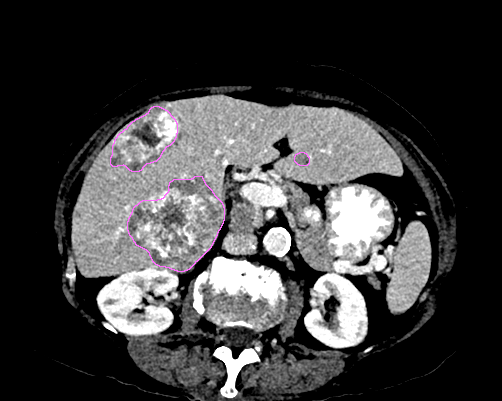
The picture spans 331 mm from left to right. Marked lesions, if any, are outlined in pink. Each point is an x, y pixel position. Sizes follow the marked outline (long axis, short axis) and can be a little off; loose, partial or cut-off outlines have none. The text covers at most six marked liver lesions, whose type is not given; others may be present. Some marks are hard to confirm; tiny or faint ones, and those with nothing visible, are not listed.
CT of the upper abdomen, portal venous phase, axial image, narrow liver window (level 100, width 200 HU).
There are three marked areas on this slice; they are parts of two liver lesions. (1a) Heterogeneously enhancing part, 65 by 58 mm, in the liver, subcapsular, at (177, 230). (1b) Heterogeneously enhancing part, 51 by 29 mm, in the liver, at (143, 142). (2) Hypoattenuating lesion, 10 by 8 mm, in the left lobe, at (302, 159). Part 1a's values run from about 75 to 175 HU.